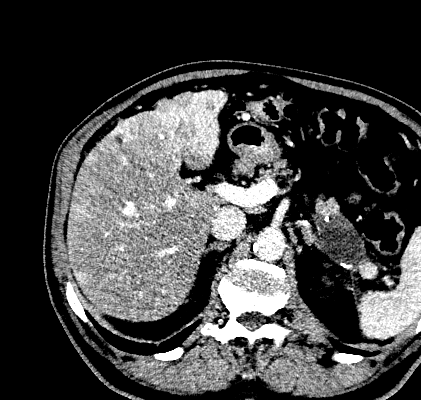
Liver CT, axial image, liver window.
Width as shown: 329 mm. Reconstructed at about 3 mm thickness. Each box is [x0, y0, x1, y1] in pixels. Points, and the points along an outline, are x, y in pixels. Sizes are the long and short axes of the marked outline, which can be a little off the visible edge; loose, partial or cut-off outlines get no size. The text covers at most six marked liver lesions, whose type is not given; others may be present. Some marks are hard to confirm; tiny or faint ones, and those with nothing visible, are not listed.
FINDINGS: This slice shows at least three marked areas that join into one lesion outside it. (1a) Lobulated part in the liver, at (183, 102). (1b) Hypoattenuating part in the liver, subcapsular, at (193, 160). (1c) 9 by 7 mm hypoattenuating part in the right liver lobe, toward the front, within [115, 135, 123, 144]. Part 1a may consist of adjoining lesions.